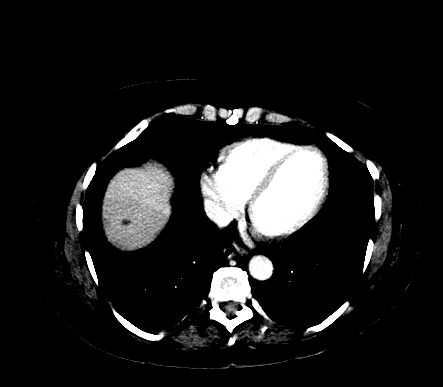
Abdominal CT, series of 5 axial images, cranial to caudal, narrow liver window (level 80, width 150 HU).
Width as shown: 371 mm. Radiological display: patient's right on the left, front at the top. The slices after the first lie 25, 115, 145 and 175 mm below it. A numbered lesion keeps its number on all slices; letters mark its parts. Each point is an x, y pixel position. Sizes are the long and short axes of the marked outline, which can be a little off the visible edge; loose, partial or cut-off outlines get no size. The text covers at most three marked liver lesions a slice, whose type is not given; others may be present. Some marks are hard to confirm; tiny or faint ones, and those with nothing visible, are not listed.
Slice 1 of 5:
(1) This slice shows a hypoattenuating lesion in the right liver lobe, about 0.6 x 0.4 cm. It is too small to characterize. It lies at (125, 222).
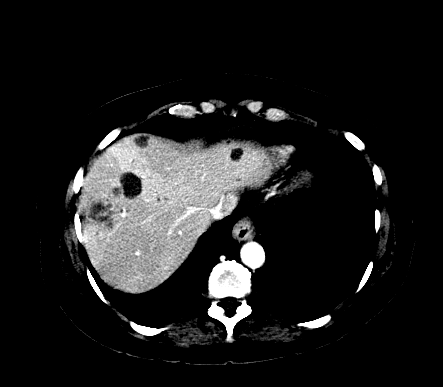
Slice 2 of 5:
Four marked liver lesions are seen on this slice. (2) 2.4 x 2.1 cm hypoattenuating lesion in the right hepatic lobe, at (130, 185). (3) 2.5 x 1.8 cm hypoattenuating focal lesion in the right hepatic lobe, at (99, 213). (4) Rounded hypoattenuating lesion, 1.2 x 1.0 cm, in the liver, subcapsular, at (141, 141). Lesion 2 is hypoattenuating to the liver parenchyma by about 105 HU (10 versus 115 HU). It is heterogeneous.
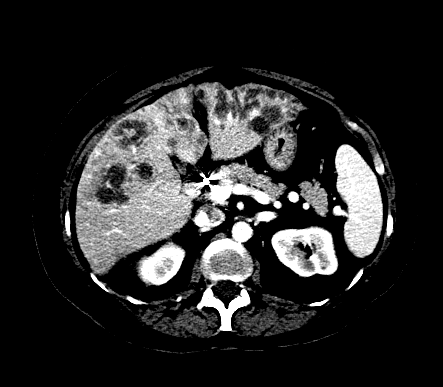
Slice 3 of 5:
This slice shows four marked areas that join into one lesion outside it. (5a) Hypoattenuating part, 9.3 x 4.3 cm, in the left hepatic lobe, at (263, 108). (5b) Large lobulated hypoattenuating part, in the right hepatic lobe, at (111, 186). (5c) Hypoattenuating part, in the liver, at (180, 116). Part 5a is hypoattenuating to the liver parenchyma by about 45 HU (60 versus 105 HU). Its attenuation is heterogeneous, from about 20 to 115 HU.
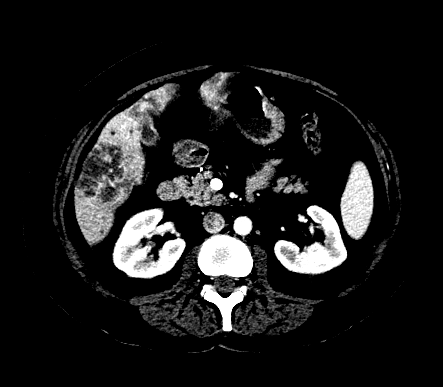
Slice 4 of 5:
One marked liver lesion appears as at least three separate parts on this slice. (5a) 5.3 x 4.7 cm rounded hypoattenuating part in the right liver lobe, abutting the liver capsule, at (106, 173). (5b) Hypoattenuating part, in the liver, at (145, 109). (5c) Hypoattenuating part in the left hepatic lobe, subcapsular, at (214, 82). Part 5a is hypoattenuating to the liver parenchyma by about 55 HU (50 versus 105 HU). It is heterogeneous, ranging from about 20 to 105 HU.
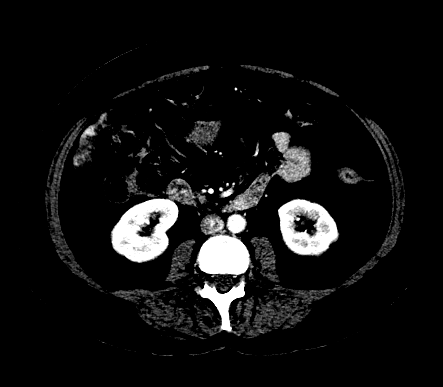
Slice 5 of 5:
(5) Mass lesion in the right hepatic lobe. This slice passes near its lower end. It lies at (89, 149).
Impression: Six marked liver lesions are seen on these slices in both lobes.